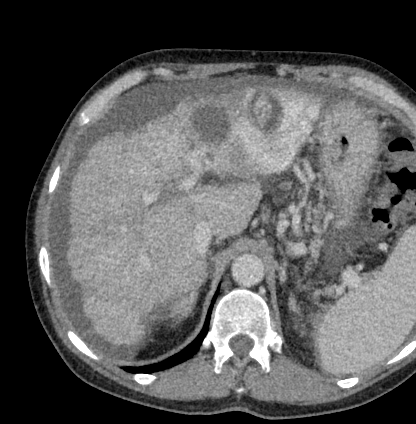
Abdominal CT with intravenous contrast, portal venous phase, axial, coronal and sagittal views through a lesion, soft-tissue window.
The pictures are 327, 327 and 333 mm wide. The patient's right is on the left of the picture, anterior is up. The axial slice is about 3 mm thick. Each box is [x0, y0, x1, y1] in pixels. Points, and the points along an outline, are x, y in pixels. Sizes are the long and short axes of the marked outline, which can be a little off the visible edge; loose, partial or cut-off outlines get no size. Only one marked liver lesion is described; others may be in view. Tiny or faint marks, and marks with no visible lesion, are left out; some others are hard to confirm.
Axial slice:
A hypoattenuating mass lesion is seen in the left lobe; it measures about 3.3 x 2.6 cm on this slice. Its attenuation is about 50 HU; the adjacent liver is about 110 HU. It enhances only in part, measuring from about 5 to 105 HU. Its margin is well defined. Its bounding box is [249, 93, 282, 133].
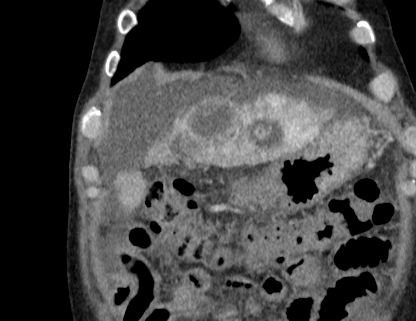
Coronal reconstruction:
2.8 x 2.5 cm. Its bounding box is [249, 118, 282, 149].
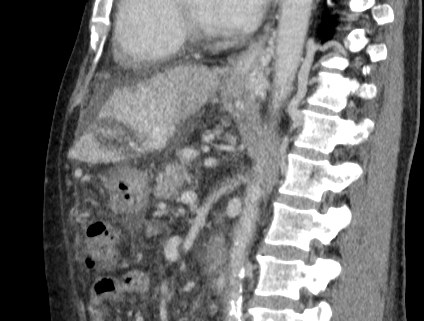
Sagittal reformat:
3.9 x 2.5 cm. Position: [94, 117, 142, 153].
IMPRESSION: The lesion is 2.7 x 3.9 x 2.9 cm in extent (transverse x anteroposterior x craniocaudal), about 13 mL.